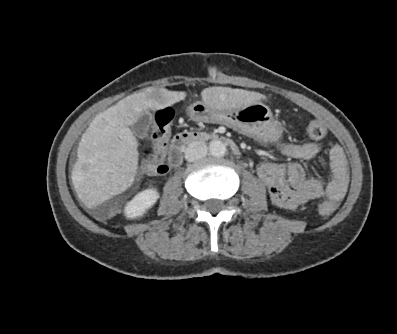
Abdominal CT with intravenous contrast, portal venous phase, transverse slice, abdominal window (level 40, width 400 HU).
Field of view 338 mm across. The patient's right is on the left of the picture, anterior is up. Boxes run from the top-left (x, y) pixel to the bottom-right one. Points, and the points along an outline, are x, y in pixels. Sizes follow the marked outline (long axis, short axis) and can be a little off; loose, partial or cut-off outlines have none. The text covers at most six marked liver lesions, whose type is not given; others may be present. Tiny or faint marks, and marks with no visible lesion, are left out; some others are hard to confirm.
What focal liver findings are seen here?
There is a hypoattenuating focal lesion in the liver, measuring about 1.4 x 1.0 cm.
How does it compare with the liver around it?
It measures about 60 HU against about 100 HU in the liver around it.
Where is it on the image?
Its outline runs through 153,91 161,92 164,96 164,101 161,103 152,101 149,98 149,94.